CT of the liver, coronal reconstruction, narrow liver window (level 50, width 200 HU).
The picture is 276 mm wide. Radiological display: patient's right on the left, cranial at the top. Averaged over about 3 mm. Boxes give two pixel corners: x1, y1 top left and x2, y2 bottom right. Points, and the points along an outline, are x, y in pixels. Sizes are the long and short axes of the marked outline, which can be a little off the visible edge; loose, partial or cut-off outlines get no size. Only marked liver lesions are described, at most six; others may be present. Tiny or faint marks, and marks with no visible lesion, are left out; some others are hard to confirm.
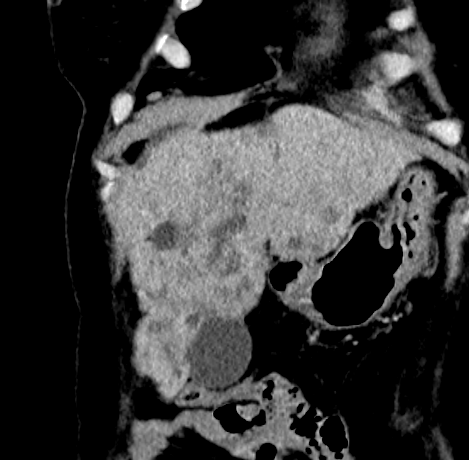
On this image: This plane shows at least six marked areas, which belong to at least five liver lesions. (1a) Large faintly hypoattenuating part in the liver, at (215, 240). (2) Lobulated slightly hypoattenuating lesion, in the left liver lobe, at (313, 200). Only its margin lies in this plane. (1b) Faintly hypoattenuating part, in the left liver lobe, at (297, 246). (3) Hypoattenuating focal lesion, mainly in the right lobe, at (170, 349). (4) Hypoattenuating focal lesion in the left liver lobe, at (264, 129). (5) Hypoattenuating focal lesion, 4 mm, in the liver, within x1=175 y1=369 x2=181 y2=374. At this size, lesion 5 is too small to characterize. Part 1a measures about 55 HU against about 70 HU in the liver around it. It is heterogeneous, ranging from about 20 to 75 HU. It may consist of adjoining lesions.
Conclusion: Multiple liver lesions in both lobes. All are hypoattenuating to the liver.